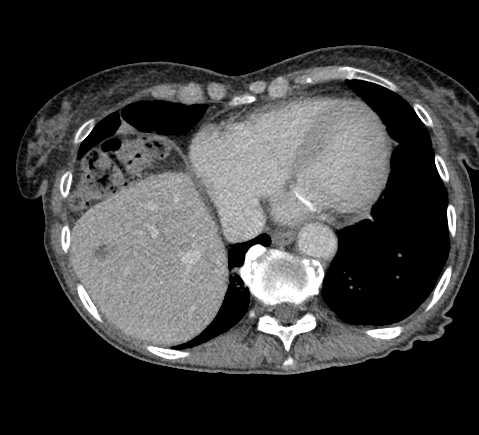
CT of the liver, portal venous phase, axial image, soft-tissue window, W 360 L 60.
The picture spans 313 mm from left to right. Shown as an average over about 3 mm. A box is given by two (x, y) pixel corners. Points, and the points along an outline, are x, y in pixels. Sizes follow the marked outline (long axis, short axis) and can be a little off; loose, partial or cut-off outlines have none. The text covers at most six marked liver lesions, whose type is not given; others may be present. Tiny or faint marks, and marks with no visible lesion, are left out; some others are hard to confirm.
There is a poorly enhancing, hypoattenuating lesion in the right hepatic lobe. This slice passes near its lower end. Its attenuation is about 45 HU; the adjacent liver is about 95 HU. Location on the image: (103, 251).